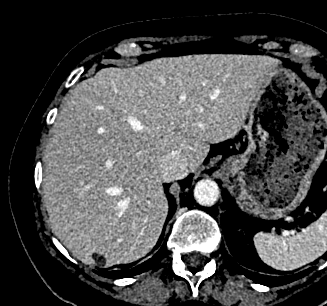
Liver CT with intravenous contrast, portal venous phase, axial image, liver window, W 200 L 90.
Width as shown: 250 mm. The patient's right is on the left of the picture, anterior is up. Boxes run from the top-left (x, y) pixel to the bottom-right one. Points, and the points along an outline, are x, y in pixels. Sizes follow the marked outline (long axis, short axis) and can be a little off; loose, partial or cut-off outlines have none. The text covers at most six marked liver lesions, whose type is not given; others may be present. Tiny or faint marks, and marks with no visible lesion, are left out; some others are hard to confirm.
On this image: This slice shows an ovoid hypoattenuating lesion in the right hepatic lobe, posteriorly, about 1.2 x 0.9 cm. Its attenuation is about 15 HU; the adjacent liver is about 105 HU. It is well defined. Location on the image: (92, 253) to (105, 265).
Summary: Ovoid hypoattenuating lesion, 1.2 cm, in the right hepatic lobe.